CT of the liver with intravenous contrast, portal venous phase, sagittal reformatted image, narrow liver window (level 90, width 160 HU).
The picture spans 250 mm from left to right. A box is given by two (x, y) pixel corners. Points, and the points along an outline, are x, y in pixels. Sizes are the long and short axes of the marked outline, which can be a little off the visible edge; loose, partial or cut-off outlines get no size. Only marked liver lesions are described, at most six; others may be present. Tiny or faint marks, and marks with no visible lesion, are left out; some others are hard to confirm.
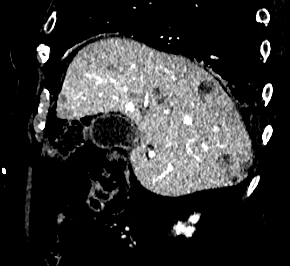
There are at least eight marked areas on this plane; they are parts of at least seven liver lesions. (1) Hypoattenuating lesion, 27 x 10 mm overall, in the right hepatic lobe, toward the back, outline (223, 154) (229, 154) (229, 157) (233, 162) (229, 168) (232, 170) (232, 173) (237, 177) (237, 180) (235, 182) (229, 179) (226, 173) (228, 169) (221, 165) (220, 158) (221, 155). (2) Hypoattenuating, poorly enhancing focal lesion, 18 x 12 mm, in the right lobe, toward the back, within (198, 81)-(213, 100). (3) Ovoid hypoattenuating, poorly enhancing lesion, 13 x 9 mm, in the right liver lobe, posteriorly, abutting the liver capsule, within (239, 161)-(250, 174). (4a) 8 mm hypoattenuating part in the right liver lobe, within (157, 97)-(165, 104). (4b) Hypoattenuating part, 7 mm, in the right hepatic lobe, within (154, 88)-(160, 95). (5) 6 mm hypoattenuating focal lesion in the right hepatic lobe, anteriorly, within (60, 95)-(66, 101). At this size, lesion 5 is too small to characterize. Lesion 1 is hypoattenuating to the liver parenchyma by about 40 HU (70 versus 110 HU). It may consist of adjoining lesions.